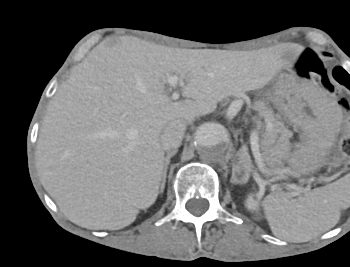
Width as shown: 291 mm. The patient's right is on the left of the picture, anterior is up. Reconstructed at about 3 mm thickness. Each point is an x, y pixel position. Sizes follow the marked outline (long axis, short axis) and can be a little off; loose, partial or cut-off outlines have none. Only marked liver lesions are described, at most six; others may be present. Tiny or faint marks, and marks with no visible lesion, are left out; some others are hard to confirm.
Abdominal CT, axial image, soft-tissue window.
{"findings": "This slice shows two marked liver lesions. (1) 12 by 12 mm hypoattenuating lesion in the left hepatic lobe, at (288, 55). (2) Hypoattenuating lesion in the liver, at (112, 42). It is larger on the slices above.", "appearance": "Lesion 1 is hypoattenuating to the liver parenchyma by about 35 HU (55 versus 90 HU).", "impression": "Two liver lesions, the largest 1.2 cm on this slice."}